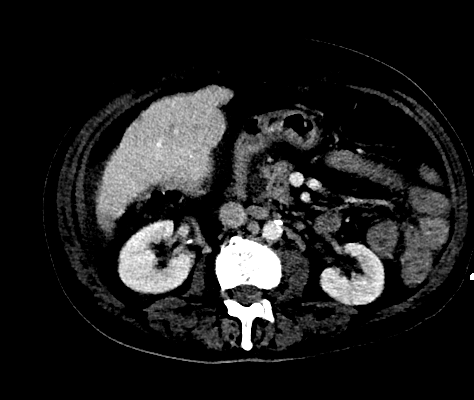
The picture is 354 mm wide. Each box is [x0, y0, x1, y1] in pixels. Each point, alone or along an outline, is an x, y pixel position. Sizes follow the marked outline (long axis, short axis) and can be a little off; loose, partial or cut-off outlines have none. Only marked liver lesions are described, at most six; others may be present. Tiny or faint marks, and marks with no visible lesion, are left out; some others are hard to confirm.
CT abdomen with intravenous contrast, portal venous phase, axial image, narrow liver window (level 80, width 150 HU).
This slice shows a hypoattenuating lesion in the liver. It is larger on the slices above. Location on the image: (204, 184).